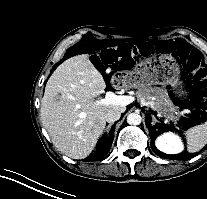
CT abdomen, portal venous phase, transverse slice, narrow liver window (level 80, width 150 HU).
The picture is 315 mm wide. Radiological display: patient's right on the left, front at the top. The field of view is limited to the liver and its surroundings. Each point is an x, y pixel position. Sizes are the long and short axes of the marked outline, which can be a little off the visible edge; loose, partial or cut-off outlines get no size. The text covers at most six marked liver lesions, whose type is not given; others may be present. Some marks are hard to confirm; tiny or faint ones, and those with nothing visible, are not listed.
Description: Hypoattenuating lesion in the right lobe. Location on the image: (59, 94).
IMPRESSION: Hypoattenuating lesion in the right lobe on this slice.